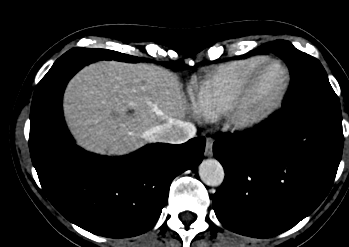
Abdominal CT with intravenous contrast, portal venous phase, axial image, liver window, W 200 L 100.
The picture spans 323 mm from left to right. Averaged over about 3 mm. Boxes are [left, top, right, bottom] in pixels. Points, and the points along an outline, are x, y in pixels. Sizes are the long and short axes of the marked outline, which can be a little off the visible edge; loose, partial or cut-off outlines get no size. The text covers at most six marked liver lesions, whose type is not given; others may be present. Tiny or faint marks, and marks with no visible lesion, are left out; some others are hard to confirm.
{"findings": "There is a hypoattenuating focal lesion in the liver, measuring about 0.8 cm. It is too small to characterize.", "position": "Its bounding box is [126, 109, 134, 115].", "impression": "Hypoattenuating focal lesion in the liver, up to 8 mm here."}